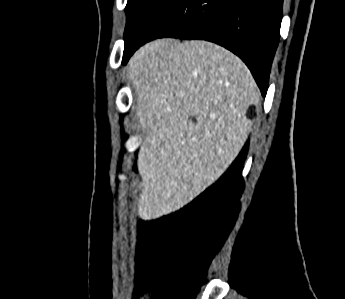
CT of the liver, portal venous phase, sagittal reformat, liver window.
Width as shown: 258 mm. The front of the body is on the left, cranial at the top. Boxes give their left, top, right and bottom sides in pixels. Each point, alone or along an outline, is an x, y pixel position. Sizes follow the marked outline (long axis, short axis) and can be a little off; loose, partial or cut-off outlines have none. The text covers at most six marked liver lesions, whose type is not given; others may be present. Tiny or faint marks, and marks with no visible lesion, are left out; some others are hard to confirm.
{"findings": "This plane shows two marked liver lesions. (1) 1.2 x 0.9 cm hypoattenuating lesion in the right liver lobe, toward the back, within left=246, top=104, right=257, bottom=119. (2) 0.7 cm hypoattenuating focal lesion in the right lobe, within left=188, top=115, right=196, bottom=122.", "appearance": "Lesion 1's attenuation is about 5 HU; the adjacent liver is about 95 HU. Its margin is well defined.", "impression": "Two liver lesions in the right lobe, the largest 1.2 cm on this plane."}